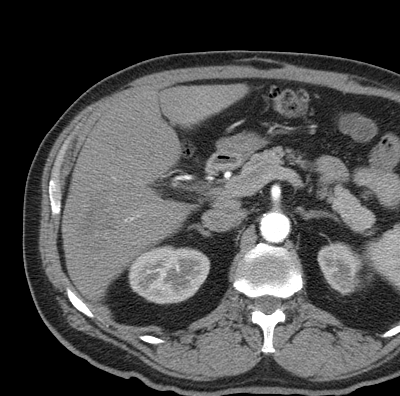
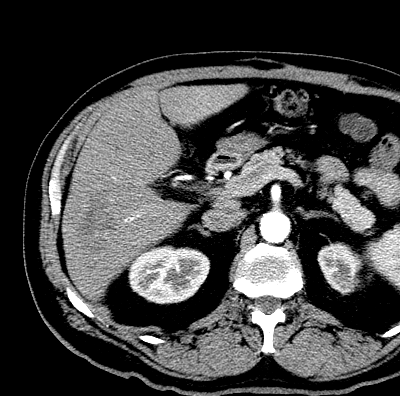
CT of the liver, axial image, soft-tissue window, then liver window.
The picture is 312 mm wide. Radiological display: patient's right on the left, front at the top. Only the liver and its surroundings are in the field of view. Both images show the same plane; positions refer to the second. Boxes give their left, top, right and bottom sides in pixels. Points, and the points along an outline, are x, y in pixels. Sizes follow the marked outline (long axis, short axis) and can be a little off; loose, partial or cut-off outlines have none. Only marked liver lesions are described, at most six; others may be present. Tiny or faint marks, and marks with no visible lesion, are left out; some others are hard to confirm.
There is a faintly hypoattenuating mass in the right lobe. It is hypoattenuating to the liver parenchyma by about 15 HU (45 versus 60 HU). It lies at (94, 224).